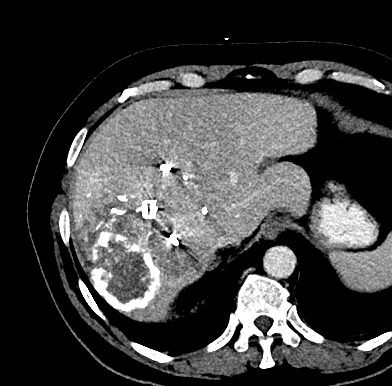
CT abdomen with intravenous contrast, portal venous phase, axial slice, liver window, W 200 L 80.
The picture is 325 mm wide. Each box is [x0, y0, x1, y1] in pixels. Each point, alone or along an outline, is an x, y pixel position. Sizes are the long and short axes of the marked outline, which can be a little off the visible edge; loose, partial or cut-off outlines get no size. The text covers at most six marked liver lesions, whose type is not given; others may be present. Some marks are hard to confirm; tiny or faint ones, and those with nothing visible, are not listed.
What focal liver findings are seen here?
A large heterogeneous mass lesion is seen in the right lobe.
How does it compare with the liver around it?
It contains markedly hyperattenuating material (over 300 HU) at (100, 285).
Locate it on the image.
Location on the image: (133, 269).